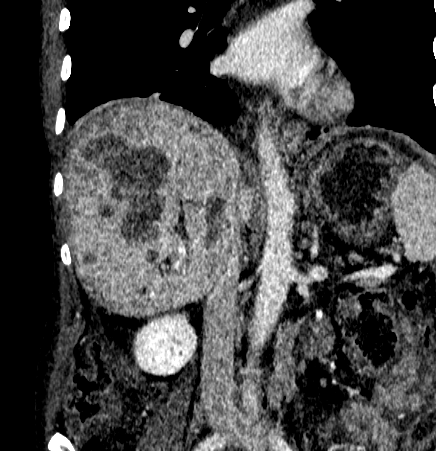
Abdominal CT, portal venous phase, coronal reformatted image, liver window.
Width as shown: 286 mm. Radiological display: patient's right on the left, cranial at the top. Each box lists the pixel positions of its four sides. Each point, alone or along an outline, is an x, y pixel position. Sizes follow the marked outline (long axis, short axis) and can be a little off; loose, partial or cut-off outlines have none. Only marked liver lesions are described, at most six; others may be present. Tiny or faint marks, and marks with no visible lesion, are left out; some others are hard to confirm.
FINDINGS: This plane shows five marked areas, which belong to two liver lesions. (1a) Lobulated hypoattenuating, poorly enhancing part in the right hepatic lobe, 7.9 x 4.6 cm overall, within left=80, top=133, right=170, bottom=243. (1b) 3.3 x 1.5 cm poorly enhancing, hypoattenuating part in the liver, within left=203, top=195, right=225, bottom=244. (1c) 1.2 x 1.0 cm rounded poorly enhancing, hypoattenuating part in the right hepatic lobe, within left=98, top=204, right=114, bottom=218. (2) Hypoattenuating focal lesion, in the right hepatic lobe, at (87, 258). Only its margin lies in this plane. (1d) Hypoattenuating part, 0.7 cm, in the right lobe, within left=148, top=250, right=156, bottom=260. Part 1a's attenuation is about 55 HU; the adjacent liver is about 110 HU. It could be a cluster of lesions or two adjacent lesions that have merged. It is well circumscribed.
Conclusion: Multiple liver lesions, up to 7.9 cm here. All are hypoattenuating to the liver.